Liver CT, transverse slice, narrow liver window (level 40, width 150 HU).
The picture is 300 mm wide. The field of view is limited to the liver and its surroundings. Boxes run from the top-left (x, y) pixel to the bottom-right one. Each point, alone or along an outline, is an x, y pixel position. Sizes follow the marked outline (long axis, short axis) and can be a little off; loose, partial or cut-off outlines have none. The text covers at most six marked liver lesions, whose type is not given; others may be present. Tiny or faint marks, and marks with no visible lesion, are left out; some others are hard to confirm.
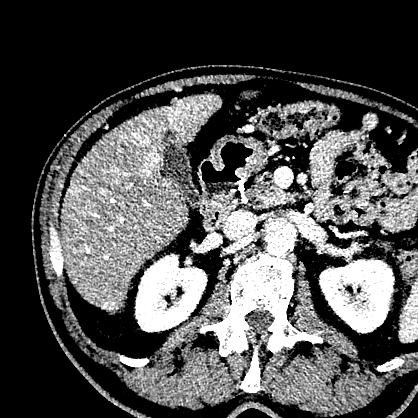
{"findings": "Hyperattenuating lesion in the right liver lobe.", "appearance": "It is hyperattenuating to the liver parenchyma by about 30 HU (90 versus 60 HU).", "position": "It lies at (149, 167).", "impression": "Hyperattenuating lesion in the right liver lobe on this slice."}